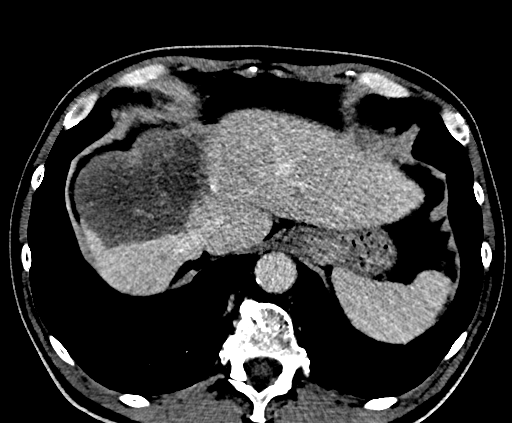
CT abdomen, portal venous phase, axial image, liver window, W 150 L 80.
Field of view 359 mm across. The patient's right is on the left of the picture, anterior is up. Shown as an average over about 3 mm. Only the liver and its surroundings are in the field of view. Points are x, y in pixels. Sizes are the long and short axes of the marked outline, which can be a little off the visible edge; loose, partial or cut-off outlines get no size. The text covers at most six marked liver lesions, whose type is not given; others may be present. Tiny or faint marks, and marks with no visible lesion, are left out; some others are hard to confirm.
This slice shows a hypoattenuating, poorly enhancing mass mainly in the right lobe, about 10.2 x 7.1 cm. Its attenuation is about 45 HU; the adjacent liver is about 95 HU.